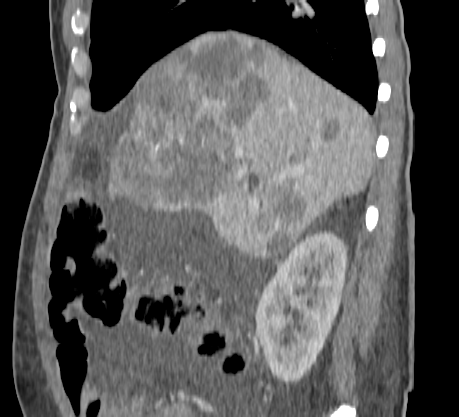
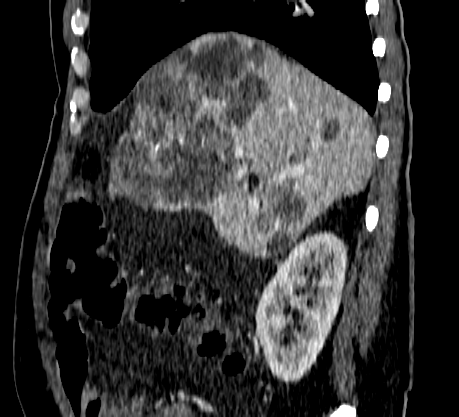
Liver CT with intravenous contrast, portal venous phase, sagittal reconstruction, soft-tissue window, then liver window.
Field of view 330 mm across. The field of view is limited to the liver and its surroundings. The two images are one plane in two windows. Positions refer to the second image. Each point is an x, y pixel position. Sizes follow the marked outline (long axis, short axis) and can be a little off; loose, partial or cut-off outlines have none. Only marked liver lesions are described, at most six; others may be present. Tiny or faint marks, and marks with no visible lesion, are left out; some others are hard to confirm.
Findings: At least five marked liver lesions are seen on this plane. (1) Large lobulated hypoattenuating lesion, in the liver, at (198, 164). (2) 32 by 25 mm hypoattenuating mass lesion in the right liver lobe, at (289, 206). (3) Hypoattenuating, poorly enhancing lesion, 20 by 16 mm, in the right hepatic lobe, at (280, 242). (4) 15 by 14 mm hypoattenuating lesion in the right lobe, at (264, 223). (5) 16 by 13 mm round poorly enhancing, hypoattenuating focal lesion in the right liver lobe, toward the back, at (330, 129). Lesion 1's attenuation is about 55 HU; the adjacent liver is about 100 HU. It enhances only in part, measuring from about 30 to 90 HU. Its outline is notched, as when neighboring lesions touch.
IMPRESSION: Multiple liver lesions. All are hypoattenuating to the liver.